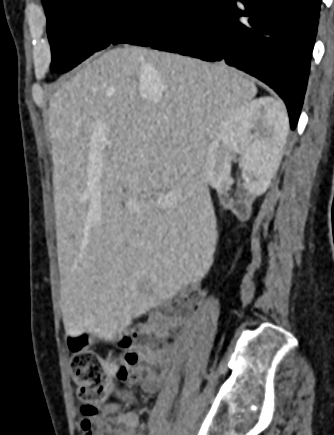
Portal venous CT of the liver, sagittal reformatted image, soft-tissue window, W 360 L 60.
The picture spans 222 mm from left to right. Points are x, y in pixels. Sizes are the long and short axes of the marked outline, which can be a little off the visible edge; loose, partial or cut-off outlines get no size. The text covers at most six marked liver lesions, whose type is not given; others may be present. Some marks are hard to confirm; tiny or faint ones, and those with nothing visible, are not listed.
This plane shows a rounded hypoattenuating lesion in the right lobe, about 1.2 x 1.2 cm. It measures about 70 HU against about 95 HU in the liver around it. Position: (145, 287).